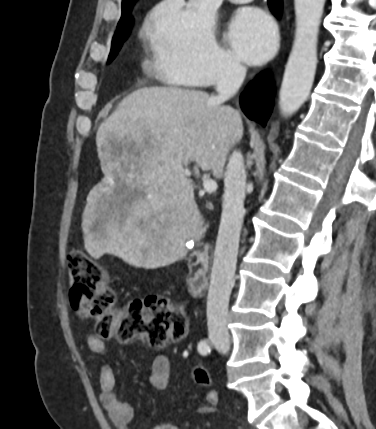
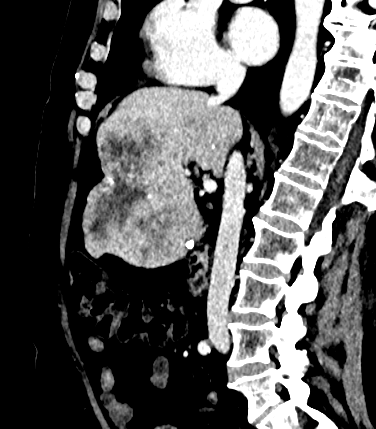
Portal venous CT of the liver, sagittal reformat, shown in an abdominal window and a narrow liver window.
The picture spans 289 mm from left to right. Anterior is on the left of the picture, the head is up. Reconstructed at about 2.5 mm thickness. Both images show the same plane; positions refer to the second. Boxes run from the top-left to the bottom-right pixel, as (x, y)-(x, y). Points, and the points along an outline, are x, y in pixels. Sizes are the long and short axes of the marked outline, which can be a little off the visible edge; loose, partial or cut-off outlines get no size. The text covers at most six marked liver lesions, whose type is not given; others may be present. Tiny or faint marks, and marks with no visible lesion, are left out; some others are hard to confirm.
There is a large hypoattenuating lesion in the left liver lobe. It measures about 65 HU against about 95 HU in the liver around it. It is partially enhancing, ranging from about 30 to 95 HU. It could be a cluster of lesions or two adjacent lesions that have merged. Location on the image: (118, 202).